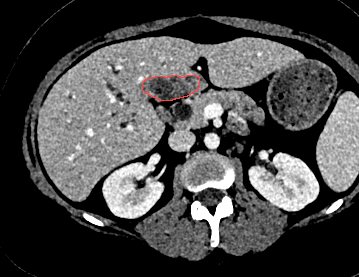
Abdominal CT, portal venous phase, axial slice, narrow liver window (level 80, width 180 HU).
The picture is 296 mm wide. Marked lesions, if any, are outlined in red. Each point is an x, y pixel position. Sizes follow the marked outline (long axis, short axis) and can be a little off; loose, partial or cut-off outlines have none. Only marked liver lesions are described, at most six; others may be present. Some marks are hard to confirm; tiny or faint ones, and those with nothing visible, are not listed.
Description: Hypoattenuating lesion in the liver, about 47 by 19 mm. It measures about 50 HU against about 95 HU in the liver around it. It is partially enhancing, ranging from about 20 to 80 HU.
IMPRESSION: Hypoattenuating lesion, 4.7 cm, in the liver.